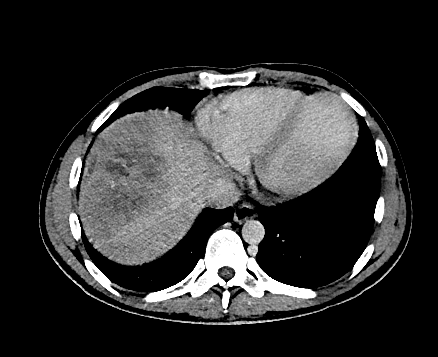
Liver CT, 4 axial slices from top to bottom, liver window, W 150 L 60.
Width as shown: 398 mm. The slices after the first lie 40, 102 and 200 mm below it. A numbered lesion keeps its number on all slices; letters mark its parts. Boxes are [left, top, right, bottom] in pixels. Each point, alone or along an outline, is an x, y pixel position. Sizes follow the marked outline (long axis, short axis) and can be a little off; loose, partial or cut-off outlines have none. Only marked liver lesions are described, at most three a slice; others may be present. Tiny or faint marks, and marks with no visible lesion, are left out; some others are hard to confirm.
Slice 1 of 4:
(1) There is a large slightly hypoattenuating mass lesion mainly in the right lobe. It is hypoattenuating to the liver parenchyma by about 15 HU (55 versus 70 HU). It lies at (127, 176).
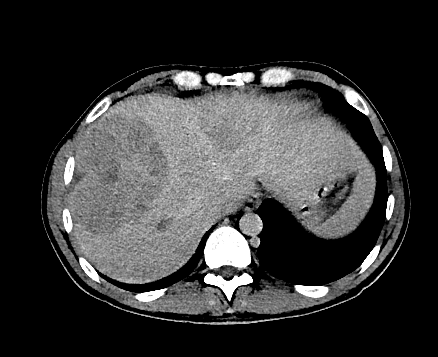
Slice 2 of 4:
Three focal liver lesions are marked on this slice. (1) 11.5 x 8.5 cm oval mildly hypoattenuating mass lesion mainly in the right lobe, within [72, 112, 168, 234]. (2) Lobulated nearly isoattenuating mass in the left hepatic lobe, at (227, 130). (3) 1.5 x 1.0 cm oval hypoattenuating lesion in the right lobe, within [156, 219, 170, 231]. Lesion 1 measures about 60 HU against about 75 HU in the liver around it.
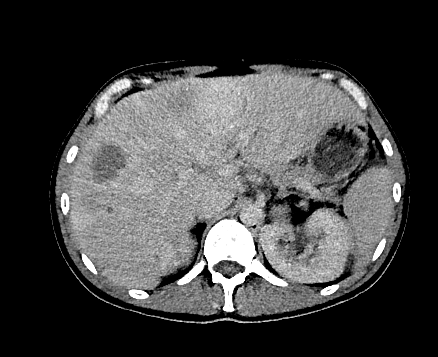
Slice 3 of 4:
Three focal liver lesions are marked on this slice. (1) Oval hypoattenuating mass lesion, in the right lobe, at (109, 159). It is larger on the slices above. (4) Mildly hypoattenuating lesion, mainly in the left lobe, at (182, 100). This slice passes near its upper end. (5) 0.4 cm hypoattenuating lesion in the right liver lobe, within [108, 208, 111, 211]. Lesion 5 is too small to characterize. Lesion 1 measures about 50 HU against about 80 HU in the liver around it.
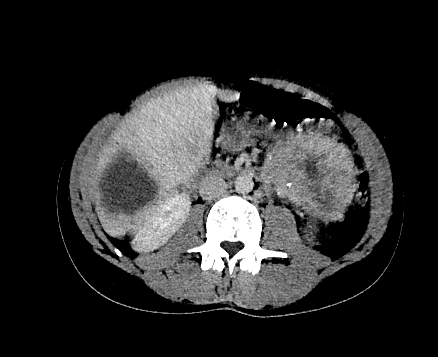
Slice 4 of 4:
(6) A round hypoattenuating lesion is seen in the right liver lobe; it measures about 6.1 x 5.6 cm on this slice. It measures about 30 HU against about 75 HU in the liver around it. It lies within [98, 151, 158, 216].
Conclusion: These slices show six marked liver lesions in both lobes.